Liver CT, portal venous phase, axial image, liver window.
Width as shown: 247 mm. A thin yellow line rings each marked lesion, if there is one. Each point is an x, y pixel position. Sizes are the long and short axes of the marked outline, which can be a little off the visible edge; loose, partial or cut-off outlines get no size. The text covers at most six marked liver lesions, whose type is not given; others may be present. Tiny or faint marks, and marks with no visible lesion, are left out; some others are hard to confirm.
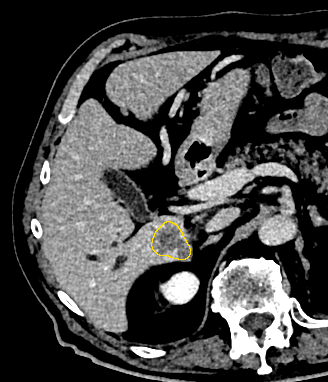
Description: A hypoattenuating lesion is seen in the right lobe; it measures about 30 by 24 mm on this slice. It is hypoattenuating to the liver parenchyma by about 35 HU (75 versus 110 HU). It shows heterogeneous contrast enhancement, from about 50 to 115 HU.
Summary: Hypoattenuating lesion in the right lobe, up to 3.0 cm here.